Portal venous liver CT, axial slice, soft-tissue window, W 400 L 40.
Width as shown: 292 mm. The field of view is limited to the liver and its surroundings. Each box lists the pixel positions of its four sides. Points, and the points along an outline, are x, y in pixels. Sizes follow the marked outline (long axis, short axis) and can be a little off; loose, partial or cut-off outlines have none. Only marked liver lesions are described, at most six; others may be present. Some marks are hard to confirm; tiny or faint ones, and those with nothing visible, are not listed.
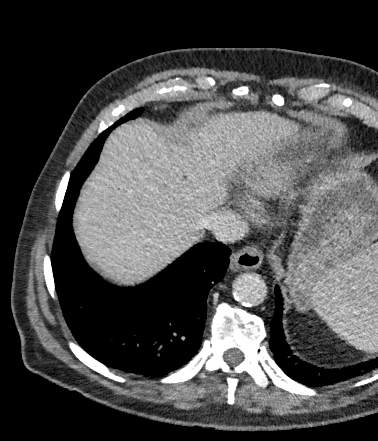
Hypoattenuating lesion in the liver, about 5 mm. It is too small to characterize. Its bounding box is left=182, top=175, right=187, bottom=180.